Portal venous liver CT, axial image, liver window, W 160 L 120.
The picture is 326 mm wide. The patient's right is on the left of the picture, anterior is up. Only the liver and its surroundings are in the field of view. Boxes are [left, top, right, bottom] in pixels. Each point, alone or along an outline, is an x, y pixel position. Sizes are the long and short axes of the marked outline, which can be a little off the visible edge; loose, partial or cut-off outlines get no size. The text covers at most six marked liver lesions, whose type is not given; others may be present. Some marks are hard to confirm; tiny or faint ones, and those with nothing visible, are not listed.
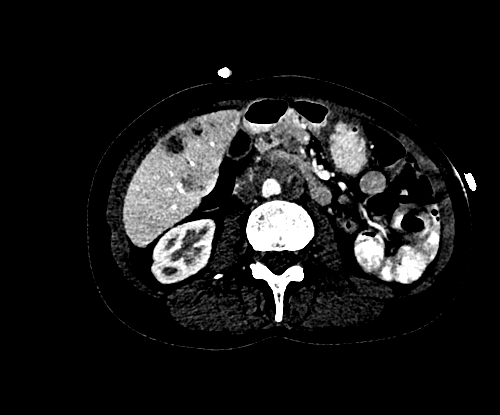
FINDINGS: Three marked liver lesions are seen on this slice. (1) Round poorly enhancing, hypoattenuating focal lesion, 1.5 x 1.4 cm, in the right hepatic lobe, anteriorly, outline 177,132 181,134 184,146 180,152 171,153 165,149 163,141 170,134. (2) Hypoattenuating lesion, in the right hepatic lobe, at (189, 183). It is larger on the slices above. (3) 0.7 cm hypoattenuating focal lesion in the liver, outline 195,126 199,126 201,128 202,131 200,134 194,134 192,132 192,128. At this size, lesion 3 is too small to characterize. Lesion 1 measures about 55 HU against about 145 HU in the liver around it.
Summary: Multiple liver lesions, up to 1.5 cm here. All are hypoattenuating to the liver.